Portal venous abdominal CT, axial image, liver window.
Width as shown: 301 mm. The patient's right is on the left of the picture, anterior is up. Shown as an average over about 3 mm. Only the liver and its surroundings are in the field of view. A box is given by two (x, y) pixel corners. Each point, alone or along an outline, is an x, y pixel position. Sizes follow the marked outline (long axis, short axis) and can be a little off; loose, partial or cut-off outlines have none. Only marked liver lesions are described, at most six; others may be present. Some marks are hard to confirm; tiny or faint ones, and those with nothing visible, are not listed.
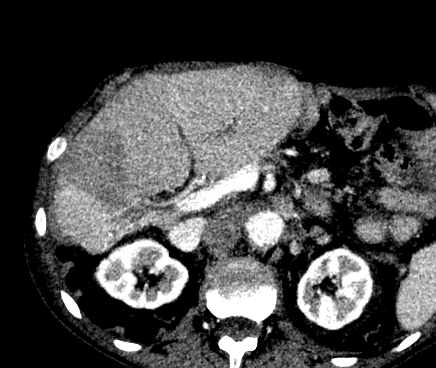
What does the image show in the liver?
There is a hypoattenuating mass lesion in the right hepatic lobe, measuring about 57 x 46 mm.
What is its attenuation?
It is hypoattenuating to the liver parenchyma by about 25 HU (85 versus 110 HU).
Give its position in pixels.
Outline: (89, 129) (105, 129) (113, 131) (120, 137) (125, 153) (123, 166) (128, 178) (128, 184) (122, 205) (116, 207) (104, 205) (93, 194) (79, 188) (67, 180) (63, 174) (62, 162) (65, 154) (78, 137).